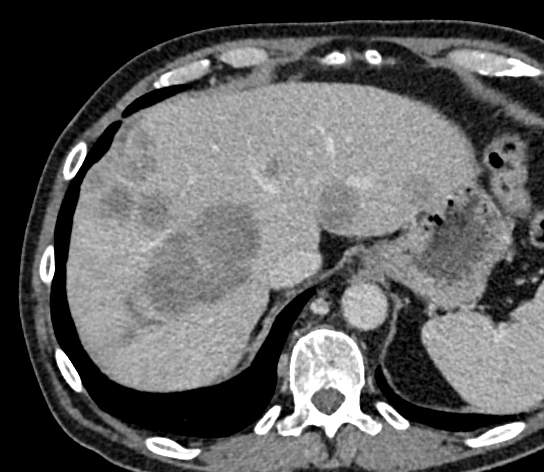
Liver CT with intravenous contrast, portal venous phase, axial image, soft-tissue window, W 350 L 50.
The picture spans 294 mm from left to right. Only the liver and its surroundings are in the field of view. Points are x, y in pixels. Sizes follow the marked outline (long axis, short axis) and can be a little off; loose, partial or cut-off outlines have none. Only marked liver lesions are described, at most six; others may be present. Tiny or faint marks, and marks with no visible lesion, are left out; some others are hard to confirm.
Five marked liver lesions are seen on this slice. (1) Hypoattenuating, poorly enhancing lesion, 77 x 47 mm, mostly in the right hepatic lobe, at (199, 265). (2) Hypoattenuating lesion in the right hepatic lobe, at (116, 202). This slice passes near its upper end. (3) 27 x 22 mm hypoattenuating focal lesion mainly in the left lobe, at (339, 206). (4) 17 x 17 mm hypoattenuating lesion in the left liver lobe, at (418, 189). (5) 11 x 8 mm oval poorly enhancing, hypoattenuating lesion in the left hepatic lobe, at (274, 168). Lesion 1 is hypoattenuating to the liver parenchyma by about 45 HU (55 versus 100 HU).